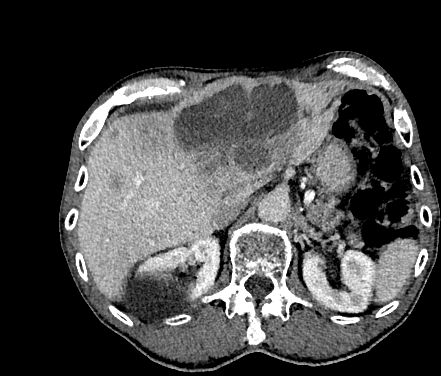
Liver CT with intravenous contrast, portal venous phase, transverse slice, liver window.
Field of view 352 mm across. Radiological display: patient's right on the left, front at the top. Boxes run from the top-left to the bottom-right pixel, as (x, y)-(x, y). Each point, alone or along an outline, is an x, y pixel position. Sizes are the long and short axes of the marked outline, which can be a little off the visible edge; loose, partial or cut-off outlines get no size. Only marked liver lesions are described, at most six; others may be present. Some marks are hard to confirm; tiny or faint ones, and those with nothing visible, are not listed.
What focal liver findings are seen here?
This slice shows at least three marked liver lesions. (1) Large poorly enhancing, hypoattenuating mass mostly in the left hepatic lobe, at (235, 131). (2) Hypoattenuating lesion, 16 x 12 mm, in the right hepatic lobe, within (109, 173)-(123, 191). (3) 7 mm hypoattenuating lesion in the right liver lobe, toward the front, within (111, 130)-(117, 137). At this size, lesion 3 is too small to characterize.
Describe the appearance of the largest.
Lesion 1 is hypoattenuating to the liver parenchyma by about 45 HU (40 versus 85 HU).